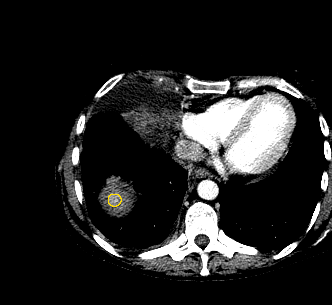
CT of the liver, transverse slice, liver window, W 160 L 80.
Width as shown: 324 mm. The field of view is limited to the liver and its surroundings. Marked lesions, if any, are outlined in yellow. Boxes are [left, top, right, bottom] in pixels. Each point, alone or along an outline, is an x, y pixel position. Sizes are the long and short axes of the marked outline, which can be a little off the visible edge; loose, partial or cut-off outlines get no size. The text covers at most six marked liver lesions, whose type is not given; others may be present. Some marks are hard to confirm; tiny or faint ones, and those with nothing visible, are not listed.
On this image: A rounded hyperattenuating lesion is seen in the right hepatic lobe, posteriorly; it measures about 1.2 x 1.1 cm on this slice. It measures about 95 HU against about 60 HU in the liver around it.
IMPRESSION: Rounded hyperattenuating lesion in the right hepatic lobe, 1.2 cm on this slice.